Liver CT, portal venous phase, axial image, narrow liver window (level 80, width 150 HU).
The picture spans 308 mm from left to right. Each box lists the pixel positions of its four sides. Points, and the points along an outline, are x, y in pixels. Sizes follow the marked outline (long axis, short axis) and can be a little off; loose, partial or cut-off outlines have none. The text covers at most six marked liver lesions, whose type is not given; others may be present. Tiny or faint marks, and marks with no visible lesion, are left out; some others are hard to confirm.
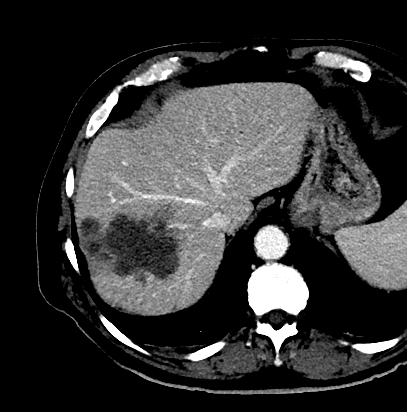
FINDINGS: There is a lobulated hypoattenuating, poorly enhancing mass in the right lobe, measuring about 81 x 61 mm overall. It is hypoattenuating to the liver parenchyma by about 55 HU (35 versus 90 HU). It may consist of adjoining lesions. Its edge follows (164, 207) (168, 207) (171, 212) (168, 225) (177, 230) (179, 240) (178, 265) (168, 277) (149, 275) (144, 282) (140, 282) (132, 276) (121, 276) (114, 271) (108, 259) (91, 255) (85, 250) (80, 230) (80, 223) (84, 219) (93, 219) (106, 229) (118, 215) (143, 218).
Impression: Lobulated hypoattenuating, poorly enhancing mass, 8.1 cm, in the right lobe.